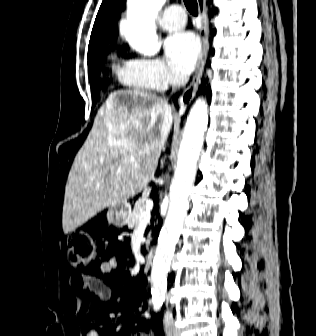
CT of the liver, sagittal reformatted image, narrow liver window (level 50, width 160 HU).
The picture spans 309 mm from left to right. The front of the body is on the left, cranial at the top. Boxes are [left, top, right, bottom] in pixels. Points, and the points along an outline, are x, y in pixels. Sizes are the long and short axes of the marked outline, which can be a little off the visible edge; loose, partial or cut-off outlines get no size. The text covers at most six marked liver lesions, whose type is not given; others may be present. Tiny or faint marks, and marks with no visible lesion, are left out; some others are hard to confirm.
FINDINGS: There is a large heterogeneous lesion mainly in the left lobe. It is heterogeneous, ranging from about 45 to 115 HU. Position: (140, 116).
IMPRESSION: Large heterogeneous lesion mainly in the left lobe.